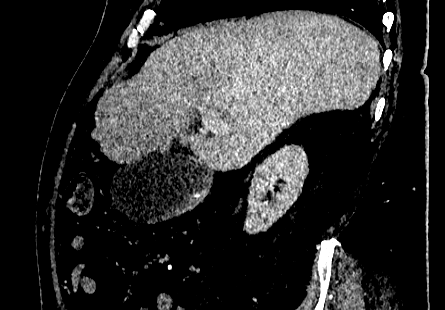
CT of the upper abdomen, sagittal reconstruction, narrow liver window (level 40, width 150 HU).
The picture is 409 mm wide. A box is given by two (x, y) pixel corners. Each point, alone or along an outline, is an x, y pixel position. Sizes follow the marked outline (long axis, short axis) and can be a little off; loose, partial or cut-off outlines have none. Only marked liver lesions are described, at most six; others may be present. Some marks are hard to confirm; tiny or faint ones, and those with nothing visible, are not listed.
A lesion is seen in the liver; it measures about 1.0 x 0.8 cm on this plane. Position: (97, 111)-(107, 119).